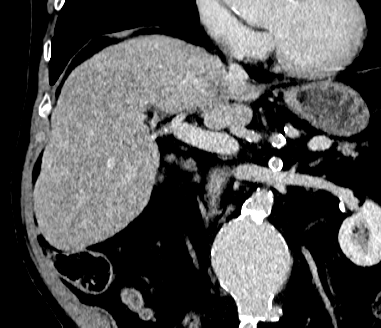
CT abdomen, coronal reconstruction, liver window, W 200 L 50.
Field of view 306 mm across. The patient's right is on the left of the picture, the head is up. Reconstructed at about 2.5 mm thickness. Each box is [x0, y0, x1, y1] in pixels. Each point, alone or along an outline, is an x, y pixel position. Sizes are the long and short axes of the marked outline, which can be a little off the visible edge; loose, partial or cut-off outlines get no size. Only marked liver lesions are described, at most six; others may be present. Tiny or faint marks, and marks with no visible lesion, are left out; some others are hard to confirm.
This plane shows a hypoattenuating focal lesion in the liver. Its attenuation is about 55 HU; the adjacent liver is about 80 HU. Location on the image: (218, 91).